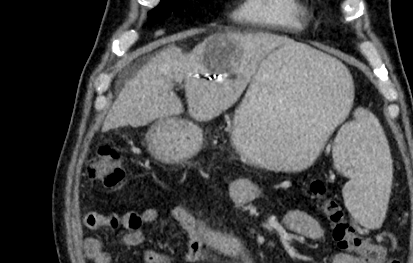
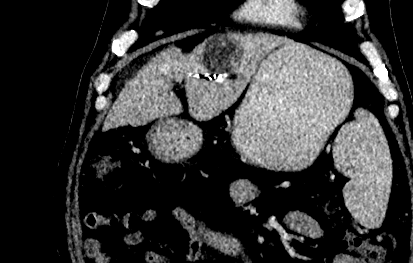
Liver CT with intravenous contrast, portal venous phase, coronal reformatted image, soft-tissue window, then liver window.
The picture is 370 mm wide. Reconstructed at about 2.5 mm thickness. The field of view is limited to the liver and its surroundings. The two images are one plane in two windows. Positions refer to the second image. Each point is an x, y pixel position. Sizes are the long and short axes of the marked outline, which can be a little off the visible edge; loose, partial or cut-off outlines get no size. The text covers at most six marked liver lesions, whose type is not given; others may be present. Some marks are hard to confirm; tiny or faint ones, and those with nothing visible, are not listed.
Description: A round poorly enhancing, hypoattenuating lesion is seen in the liver; it measures about 3.9 x 3.5 cm on this plane. It is hypoattenuating to the liver parenchyma by about 50 HU (35 versus 85 HU).
Summary: Round poorly enhancing, hypoattenuating lesion, 3.9 cm, in the liver.